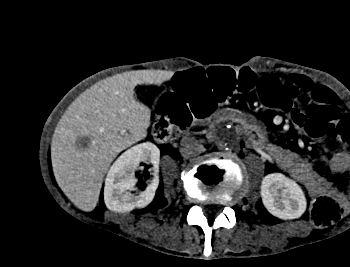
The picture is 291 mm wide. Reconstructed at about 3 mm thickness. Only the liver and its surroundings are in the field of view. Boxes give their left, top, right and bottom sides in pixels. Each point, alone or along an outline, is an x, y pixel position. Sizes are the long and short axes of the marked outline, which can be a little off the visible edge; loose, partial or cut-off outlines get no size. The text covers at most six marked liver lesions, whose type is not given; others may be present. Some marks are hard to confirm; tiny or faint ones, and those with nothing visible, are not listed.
CT of the liver, axial image, narrow liver window (level 90, width 150 HU).
This slice shows a hypoattenuating focal lesion in the right lobe, about 13 by 11 mm. It measures about 65 HU against about 100 HU in the liver around it. Position: left=76, top=136, right=89, bottom=148.